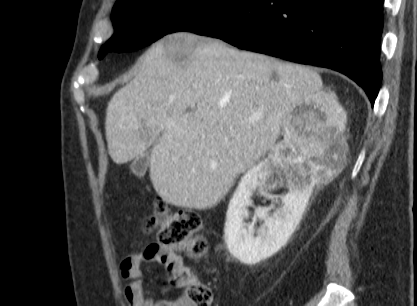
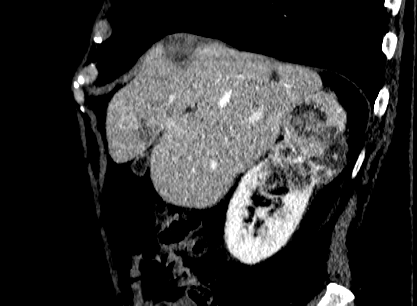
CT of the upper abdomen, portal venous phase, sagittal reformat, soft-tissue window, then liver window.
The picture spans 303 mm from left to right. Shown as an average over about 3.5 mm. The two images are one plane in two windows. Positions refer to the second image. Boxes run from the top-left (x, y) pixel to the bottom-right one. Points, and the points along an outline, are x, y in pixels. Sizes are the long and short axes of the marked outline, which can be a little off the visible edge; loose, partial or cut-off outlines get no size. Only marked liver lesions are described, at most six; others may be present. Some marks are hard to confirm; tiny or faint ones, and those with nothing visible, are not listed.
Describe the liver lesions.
Three focal liver lesions are marked on this plane. (1) Rounded hypoattenuating lesion, 27 by 24 mm, in the right lobe, within (163, 34) to (199, 66). (2) Round hypoattenuating lesion, 15 by 14 mm, in the liver, within (137, 123) to (156, 141). (3) Hypoattenuating lesion, 9 by 7 mm, in the right liver lobe, posteriorly, within (270, 70) to (278, 82).
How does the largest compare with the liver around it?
Lesion 1's attenuation is about 65 HU; the adjacent liver is about 105 HU.